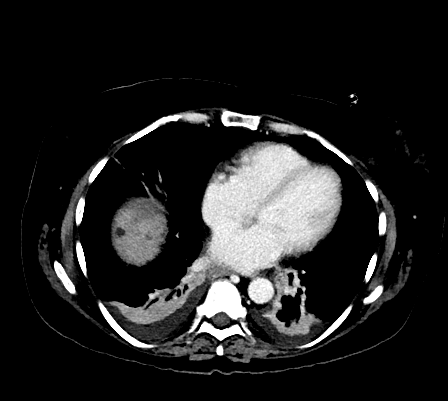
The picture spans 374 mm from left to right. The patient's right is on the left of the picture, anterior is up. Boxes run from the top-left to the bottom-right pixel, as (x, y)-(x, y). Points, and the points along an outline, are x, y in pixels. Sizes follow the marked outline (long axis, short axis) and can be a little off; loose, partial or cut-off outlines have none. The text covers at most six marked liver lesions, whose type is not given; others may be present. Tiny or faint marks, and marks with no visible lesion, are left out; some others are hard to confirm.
Liver CT with intravenous contrast, portal venous phase, axial image, liver window.
Hypoattenuating lesion in the right hepatic lobe, about 8 mm. At this size it is too small to characterize. It lies within (116, 228)-(124, 235).